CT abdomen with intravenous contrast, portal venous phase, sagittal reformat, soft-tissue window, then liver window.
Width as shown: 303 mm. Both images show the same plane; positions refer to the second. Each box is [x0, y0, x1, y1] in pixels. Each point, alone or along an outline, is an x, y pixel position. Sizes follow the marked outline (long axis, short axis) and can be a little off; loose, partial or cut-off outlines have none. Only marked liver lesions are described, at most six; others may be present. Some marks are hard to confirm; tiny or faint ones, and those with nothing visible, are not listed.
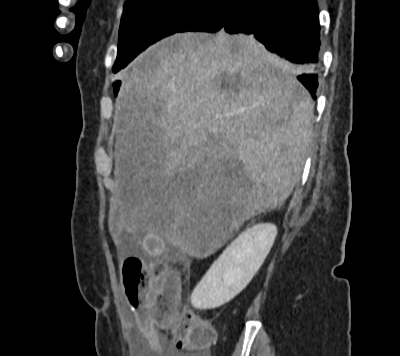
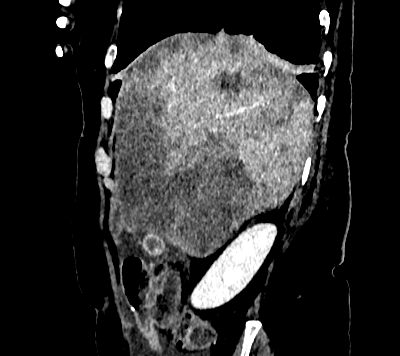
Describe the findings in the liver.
This plane shows four marked areas, which belong to two liver lesions. (1a) Large poorly enhancing, hypoattenuating part mostly in the right hepatic lobe, subcapsular, at (209, 192). (1b) Large hypoattenuating part in the right lobe, at (267, 78). (1c) Hypoattenuating part, 17 x 14 mm, in the right hepatic lobe, within [230, 38, 250, 57]. (2) Hypoattenuating lesion in the right hepatic lobe, toward the back, at (284, 149). This plane passes near its edge.
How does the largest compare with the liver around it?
Part 1a is hypoattenuating to the liver parenchyma by about 35 HU (40 versus 75 HU). Its outline is notched, as when neighboring lesions touch.